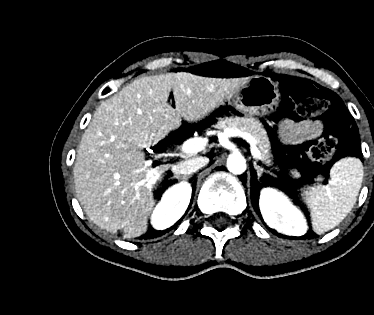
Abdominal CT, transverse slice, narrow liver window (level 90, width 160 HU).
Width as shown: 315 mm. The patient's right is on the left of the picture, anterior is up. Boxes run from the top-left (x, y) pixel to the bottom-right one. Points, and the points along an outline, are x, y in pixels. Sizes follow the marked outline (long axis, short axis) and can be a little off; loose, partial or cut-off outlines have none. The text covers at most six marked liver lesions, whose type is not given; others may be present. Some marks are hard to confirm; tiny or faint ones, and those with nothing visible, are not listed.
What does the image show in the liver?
This slice shows a hypoattenuating lesion in the right liver lobe, posteriorly. This slice passes near its lower end.
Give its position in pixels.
Location on the image: (120, 233).